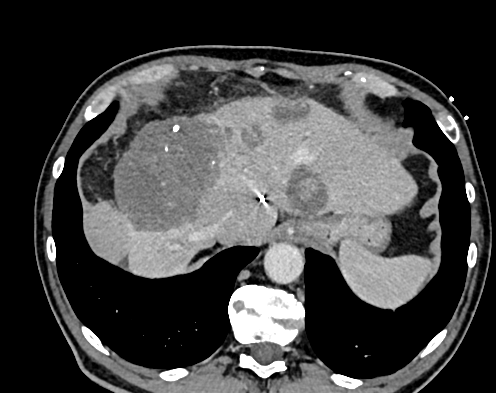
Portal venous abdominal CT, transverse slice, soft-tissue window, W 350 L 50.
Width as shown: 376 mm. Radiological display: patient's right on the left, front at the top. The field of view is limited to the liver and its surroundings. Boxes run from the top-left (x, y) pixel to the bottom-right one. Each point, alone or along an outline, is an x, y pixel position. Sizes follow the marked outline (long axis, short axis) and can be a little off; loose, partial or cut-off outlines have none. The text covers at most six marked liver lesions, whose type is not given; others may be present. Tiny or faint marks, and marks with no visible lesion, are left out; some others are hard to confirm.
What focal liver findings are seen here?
Four marked liver lesions are seen on this slice. (1) Large poorly enhancing, hypoattenuating mass lesion, in the liver, at (160, 182). (2) 38 x 31 mm hypoattenuating mass lesion in the left lobe, outline 300,165 305,165 309,167 319,176 326,186 327,200 325,205 321,209 313,213 306,213 292,208 286,193 291,174 293,170. (3) Hypoattenuating lesion, in the left lobe, abutting the liver capsule, at (293, 107). (4) 19 x 17 mm rounded hypoattenuating lesion in the left liver lobe, outline 253,124 257,125 260,128 263,135 263,140 260,144 250,147 242,140 241,130 242,128.
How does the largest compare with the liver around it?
Lesion 1's attenuation is about 45 HU; the adjacent liver is about 100 HU.